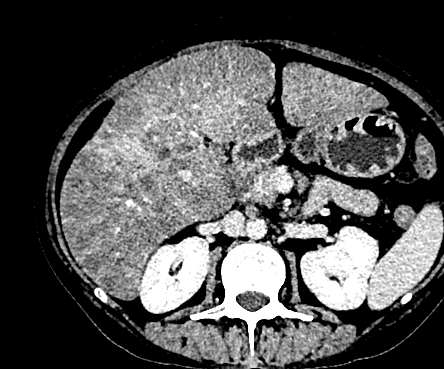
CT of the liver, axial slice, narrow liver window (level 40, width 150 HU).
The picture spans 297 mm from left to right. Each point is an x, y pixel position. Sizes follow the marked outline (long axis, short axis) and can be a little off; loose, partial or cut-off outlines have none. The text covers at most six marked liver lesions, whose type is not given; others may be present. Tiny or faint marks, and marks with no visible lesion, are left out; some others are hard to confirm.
{"findings": "This slice shows at least two marked areas that join into one lesion outside it. (1a) Large heterogeneous part, mostly in the right hepatic lobe, at (91, 183). (1b) Faintly hypoattenuating part in the liver, at (130, 114).", "appearance": "Part 1a could be a cluster of lesions or two adjacent lesions that have merged."}